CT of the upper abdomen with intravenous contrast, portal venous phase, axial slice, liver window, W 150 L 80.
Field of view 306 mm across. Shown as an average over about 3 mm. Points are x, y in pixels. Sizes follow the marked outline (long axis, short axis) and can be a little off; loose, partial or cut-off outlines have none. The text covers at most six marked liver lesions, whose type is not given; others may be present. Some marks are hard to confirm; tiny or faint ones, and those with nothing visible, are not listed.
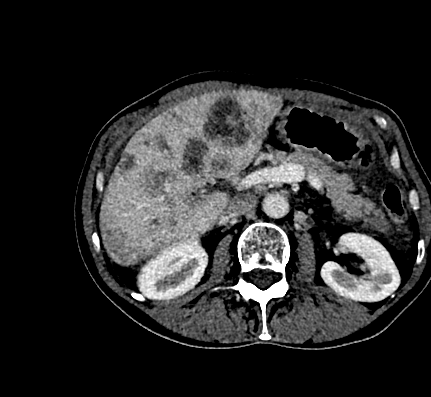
This slice shows four marked areas, which belong to two liver lesions. (1a) Lobulated poorly enhancing, hypoattenuating part in the liver, 63 x 36 mm overall, at (226, 124). (1b) Hypoattenuating part in the right hepatic lobe, at (160, 178). (2) 11 x 11 mm round poorly enhancing, hypoattenuating lesion in the right liver lobe, at (127, 161). (1c) Hypoattenuating part in the right liver lobe, toward the front, at (160, 140). Part 1a measures about 50 HU against about 90 HU in the liver around it. It may consist of adjoining lesions.